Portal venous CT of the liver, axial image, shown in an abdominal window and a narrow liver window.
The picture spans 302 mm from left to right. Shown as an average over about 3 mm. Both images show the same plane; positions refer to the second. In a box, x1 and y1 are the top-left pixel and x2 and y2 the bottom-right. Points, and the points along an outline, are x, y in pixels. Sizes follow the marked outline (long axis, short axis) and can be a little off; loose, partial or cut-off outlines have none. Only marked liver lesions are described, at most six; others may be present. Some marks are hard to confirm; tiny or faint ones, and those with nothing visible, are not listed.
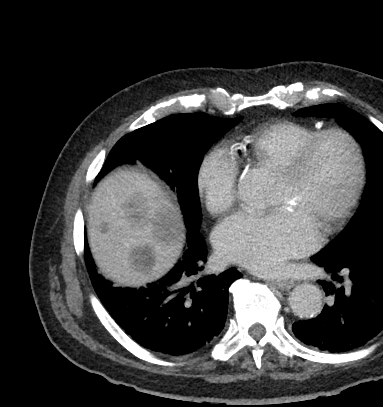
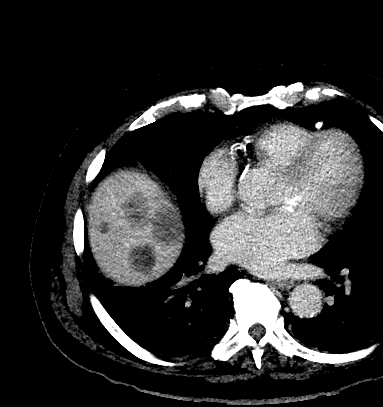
There are three marked areas on this slice; they are parts of two liver lesions. (1a) Hypoattenuating part mainly in the right lobe, subcapsular, 55 by 31 mm overall, within x1=122 y1=193 x2=184 y2=244. (2) 23 by 22 mm rounded hypoattenuating, poorly enhancing focal lesion in the right lobe, within x1=129 y1=245 x2=156 y2=273. (1b) Hypoattenuating part, in the right liver lobe, at (102, 226). Part 1a's attenuation is about 60 HU; the adjacent liver is about 100 HU. It may consist of adjoining lesions.